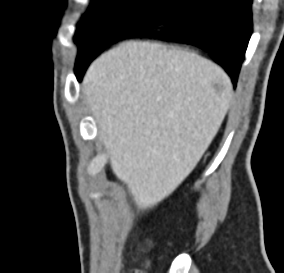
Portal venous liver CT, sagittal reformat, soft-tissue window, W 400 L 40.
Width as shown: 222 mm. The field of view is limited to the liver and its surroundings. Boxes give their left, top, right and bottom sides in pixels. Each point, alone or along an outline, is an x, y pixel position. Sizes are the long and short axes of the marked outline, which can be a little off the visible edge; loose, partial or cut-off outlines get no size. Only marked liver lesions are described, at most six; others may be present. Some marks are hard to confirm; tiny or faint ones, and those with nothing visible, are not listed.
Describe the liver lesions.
A hypoattenuating lesion is seen in the right hepatic lobe, toward the back; it measures about 11 by 10 mm on this plane.
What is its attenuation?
It measures about 70 HU against about 115 HU in the liver around it.
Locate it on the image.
Its bounding box is left=212, top=79, right=225, bottom=92.